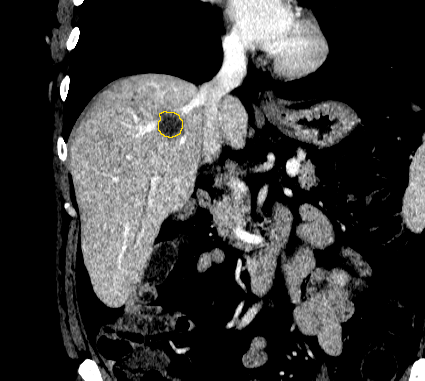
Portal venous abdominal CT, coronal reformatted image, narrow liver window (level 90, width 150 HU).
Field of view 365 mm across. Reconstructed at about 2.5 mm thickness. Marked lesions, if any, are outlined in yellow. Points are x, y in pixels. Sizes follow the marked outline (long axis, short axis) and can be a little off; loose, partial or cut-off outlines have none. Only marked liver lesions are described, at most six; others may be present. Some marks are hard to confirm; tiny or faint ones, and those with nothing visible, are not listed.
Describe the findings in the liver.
A round poorly enhancing, hypoattenuating lesion is seen in the right hepatic lobe; it measures about 23 x 20 mm on this plane.
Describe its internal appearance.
It is hypoattenuating to the liver parenchyma by about 70 HU (40 versus 110 HU).